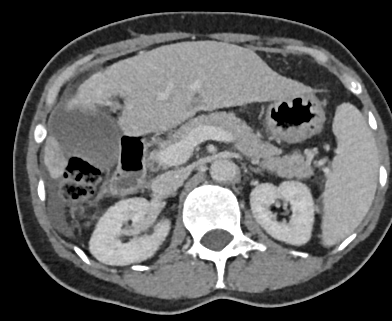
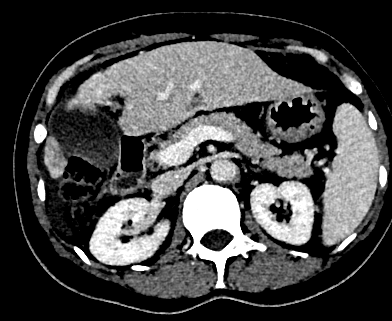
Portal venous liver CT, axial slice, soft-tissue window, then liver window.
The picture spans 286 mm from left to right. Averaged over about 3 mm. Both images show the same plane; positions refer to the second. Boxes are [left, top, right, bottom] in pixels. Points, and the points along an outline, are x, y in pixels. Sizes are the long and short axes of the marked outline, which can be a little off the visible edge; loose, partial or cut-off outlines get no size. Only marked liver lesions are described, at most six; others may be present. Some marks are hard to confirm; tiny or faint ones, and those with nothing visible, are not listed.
FINDINGS: This slice shows two marked liver lesions. (1) Slightly hypoattenuating lesion in the right liver lobe, at (56, 156). It is larger on the slices above. (2) Ovoid hypoattenuating lesion, 11 by 7 mm, in the liver, within [190, 94, 200, 107]. Lesion 1's attenuation is about 85 HU; the adjacent liver is about 100 HU.
Summary: Two liver lesions on this slice.